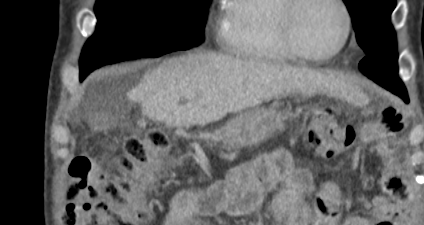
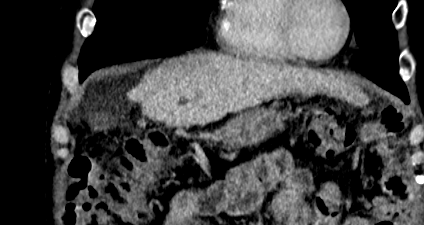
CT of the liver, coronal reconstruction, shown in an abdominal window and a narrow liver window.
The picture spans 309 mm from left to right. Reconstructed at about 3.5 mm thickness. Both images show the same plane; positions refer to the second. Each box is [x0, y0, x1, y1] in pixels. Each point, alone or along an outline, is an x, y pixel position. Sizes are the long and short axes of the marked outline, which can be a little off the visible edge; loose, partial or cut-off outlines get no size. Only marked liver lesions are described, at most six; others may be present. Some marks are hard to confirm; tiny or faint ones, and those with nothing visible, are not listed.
A hypoattenuating focal lesion is seen in the liver; it measures about 0.7 x 0.5 cm on this plane. At this size it is too small to characterize. Its edge follows 180,99 186,99 186,102 183,105 180,105 178,103.